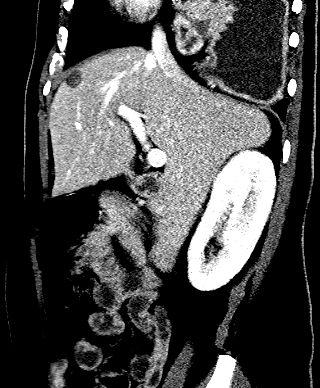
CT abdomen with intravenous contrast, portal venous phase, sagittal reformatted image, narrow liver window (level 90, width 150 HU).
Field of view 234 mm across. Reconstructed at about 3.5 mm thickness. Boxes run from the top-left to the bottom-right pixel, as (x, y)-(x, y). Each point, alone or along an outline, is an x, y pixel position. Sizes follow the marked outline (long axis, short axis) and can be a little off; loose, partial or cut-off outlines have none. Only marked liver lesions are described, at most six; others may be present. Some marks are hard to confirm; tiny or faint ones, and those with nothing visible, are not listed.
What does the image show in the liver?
Round hypoattenuating, poorly enhancing lesion in the liver, about 14 x 12 mm.
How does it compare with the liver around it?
It is hypoattenuating to the liver parenchyma by about 55 HU (55 versus 110 HU). It is well circumscribed.
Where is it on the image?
It lies within (65, 70)-(81, 87).